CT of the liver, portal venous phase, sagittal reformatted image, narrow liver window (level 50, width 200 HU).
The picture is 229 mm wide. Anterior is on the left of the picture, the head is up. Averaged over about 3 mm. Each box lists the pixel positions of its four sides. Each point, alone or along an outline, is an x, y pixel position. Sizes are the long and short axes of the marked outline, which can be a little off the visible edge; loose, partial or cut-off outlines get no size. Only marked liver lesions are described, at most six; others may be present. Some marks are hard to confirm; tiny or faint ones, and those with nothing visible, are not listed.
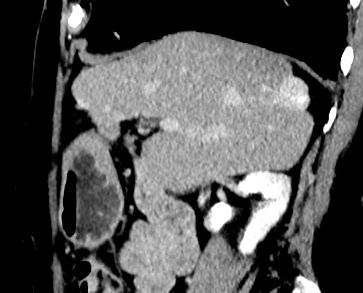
Description: A round hyperattenuating lesion is seen in the right lobe, posteriorly; it measures about 23 by 19 mm on this plane. Its attenuation is about 115 HU; the adjacent liver is about 70 HU. Its edge follows (289, 76) (300, 79) (307, 87) (309, 102) (306, 108) (297, 108) (296, 105) (281, 103) (282, 84).
Impression: Round hyperattenuating lesion in the right lobe, 2.3 cm on this plane.